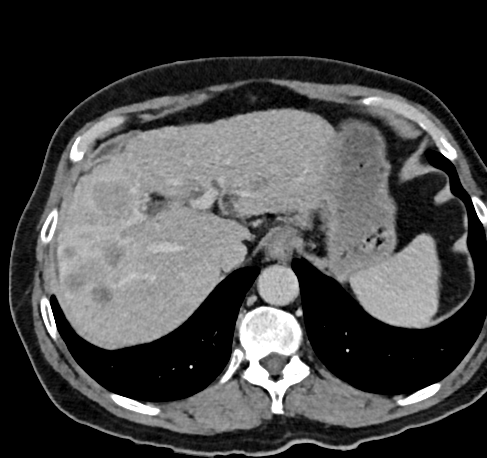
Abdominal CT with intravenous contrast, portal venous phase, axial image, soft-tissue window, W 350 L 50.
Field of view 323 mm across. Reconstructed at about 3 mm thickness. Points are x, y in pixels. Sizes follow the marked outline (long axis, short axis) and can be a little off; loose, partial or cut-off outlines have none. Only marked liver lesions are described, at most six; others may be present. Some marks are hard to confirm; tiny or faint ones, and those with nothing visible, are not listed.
This slice shows six marked areas, which belong to five liver lesions. (1) Hypoattenuating focal lesion, 27 x 24 mm, in the right lobe, at (112, 199). (2) 16 x 16 mm round hypoattenuating focal lesion in the right liver lobe, at (114, 254). (3a) Rounded poorly enhancing, hypoattenuating part, in the right liver lobe, toward the back, at (102, 295). It is larger on the slices above. (3b) Rounded hypoattenuating part in the right hepatic lobe, at (74, 281). It is larger on the slices above. (4) Hypoattenuating lesion, 12 x 9 mm, in the left lobe, at (261, 183). (5) 7 mm hypoattenuating lesion in the right hepatic lobe, at (69, 252). At this size, lesion 5 is too small to characterize. Lesion 1's attenuation is about 80 HU; the adjacent liver is about 105 HU.